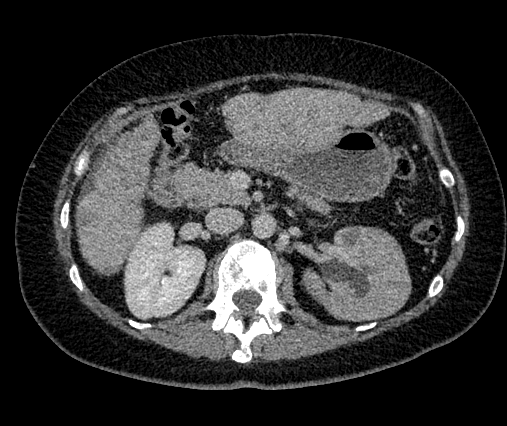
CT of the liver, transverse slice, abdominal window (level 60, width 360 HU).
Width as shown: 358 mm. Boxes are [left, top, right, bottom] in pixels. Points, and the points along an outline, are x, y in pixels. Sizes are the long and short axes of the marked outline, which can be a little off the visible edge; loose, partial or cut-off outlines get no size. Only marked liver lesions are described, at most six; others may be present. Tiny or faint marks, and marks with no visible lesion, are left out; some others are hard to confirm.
{"findings": "A hypoattenuating lesion is seen in the right hepatic lobe.", "position": "It lies at (84, 222).", "impression": "Hypoattenuating lesion in the right hepatic lobe."}